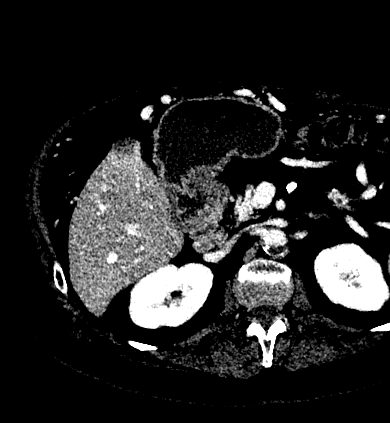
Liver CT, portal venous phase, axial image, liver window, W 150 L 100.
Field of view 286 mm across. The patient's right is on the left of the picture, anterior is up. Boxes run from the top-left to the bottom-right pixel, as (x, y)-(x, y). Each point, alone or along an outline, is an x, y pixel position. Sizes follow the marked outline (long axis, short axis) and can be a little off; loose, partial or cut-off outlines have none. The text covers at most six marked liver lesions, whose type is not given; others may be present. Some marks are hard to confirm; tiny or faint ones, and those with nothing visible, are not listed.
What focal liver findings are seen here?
This slice shows a hypoattenuating focal lesion in the right hepatic lobe, toward the front, about 16 x 11 mm.
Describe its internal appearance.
Its attenuation is about 65 HU; the adjacent liver is about 105 HU.
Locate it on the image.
Its edge follows (121, 139) (129, 139) (134, 143) (134, 149) (131, 153) (123, 153) (114, 148) (114, 144).